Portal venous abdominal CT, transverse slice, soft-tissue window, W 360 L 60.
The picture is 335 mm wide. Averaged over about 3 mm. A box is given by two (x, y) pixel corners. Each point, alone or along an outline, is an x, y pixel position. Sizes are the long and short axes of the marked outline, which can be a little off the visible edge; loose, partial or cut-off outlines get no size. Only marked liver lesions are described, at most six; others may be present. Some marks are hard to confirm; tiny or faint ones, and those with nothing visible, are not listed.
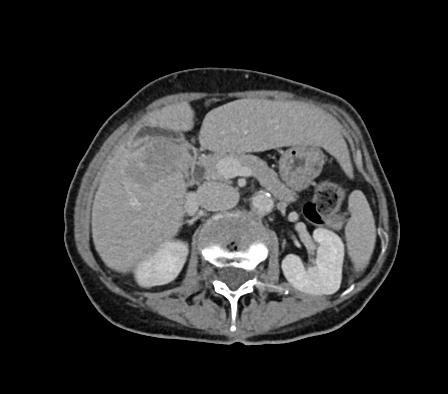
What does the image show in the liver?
There is a hypoattenuating mass lesion in the liver. It is larger on the slices above.
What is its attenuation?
It measures about 70 HU against about 90 HU in the liver around it.
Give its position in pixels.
Location on the image: (162, 158).